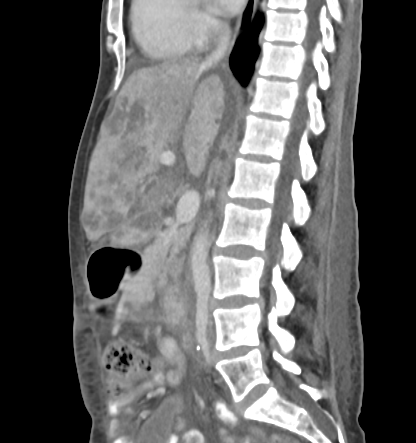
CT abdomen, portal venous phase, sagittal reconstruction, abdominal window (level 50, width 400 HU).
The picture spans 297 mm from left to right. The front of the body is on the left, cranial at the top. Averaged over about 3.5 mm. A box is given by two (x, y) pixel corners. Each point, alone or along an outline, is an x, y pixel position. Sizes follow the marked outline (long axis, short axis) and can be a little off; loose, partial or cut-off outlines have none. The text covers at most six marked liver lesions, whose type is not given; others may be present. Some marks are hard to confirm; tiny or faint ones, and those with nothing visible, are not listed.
Findings: There is a large hypoattenuating mass mostly in the left hepatic lobe, subcapsular. Its attenuation is about 70 HU; the adjacent liver is about 95 HU. It enhances unevenly, from about 40 to 105 HU. Its outline is notched, as when neighboring lesions touch. It lies at (111, 205).
Impression: Large hypoattenuating mass mostly in the left hepatic lobe.